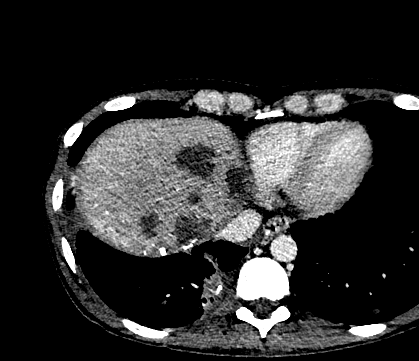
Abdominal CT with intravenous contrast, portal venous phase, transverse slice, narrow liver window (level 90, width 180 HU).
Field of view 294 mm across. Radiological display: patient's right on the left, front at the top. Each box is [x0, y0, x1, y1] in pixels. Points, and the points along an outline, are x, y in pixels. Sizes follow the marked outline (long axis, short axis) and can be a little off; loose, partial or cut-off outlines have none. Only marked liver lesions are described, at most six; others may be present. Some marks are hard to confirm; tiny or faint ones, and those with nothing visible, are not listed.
On this image: There are five marked areas on this slice; they are parts of three liver lesions. (1a) 3.0 x 2.4 cm hypoattenuating part in the liver, outline 199,143 212,148 214,151 215,167 210,180 189,174 179,168 176,163 176,155 182,148. (1b) Hypoattenuating part in the liver, at (238, 180). (2) 2.9 x 2.2 cm oval hypoattenuating, poorly enhancing lesion mostly in the right hepatic lobe, outline 181,215 194,215 199,218 209,219 211,222 211,228 209,232 199,240 193,241 187,245 178,245 173,235 173,224 175,220. (1c) Hypoattenuating, poorly enhancing part, 1.7 x 1.5 cm, in the right liver lobe, posteriorly, outline 149,213 154,213 160,221 160,226 156,234 153,236 146,236 142,232 139,224 140,219. (3) 1.1 x 0.9 cm hypoattenuating lesion in the right hepatic lobe, outline 195,191 201,192 202,197 198,203 192,204 189,202 188,198. Part 1a's attenuation is about 30 HU; the adjacent liver is about 95 HU. It is well circumscribed.
Conclusion: Multiple liver lesions. All are hypoattenuating to the liver.